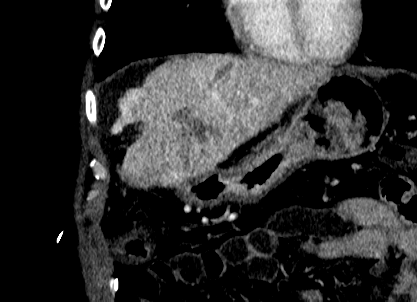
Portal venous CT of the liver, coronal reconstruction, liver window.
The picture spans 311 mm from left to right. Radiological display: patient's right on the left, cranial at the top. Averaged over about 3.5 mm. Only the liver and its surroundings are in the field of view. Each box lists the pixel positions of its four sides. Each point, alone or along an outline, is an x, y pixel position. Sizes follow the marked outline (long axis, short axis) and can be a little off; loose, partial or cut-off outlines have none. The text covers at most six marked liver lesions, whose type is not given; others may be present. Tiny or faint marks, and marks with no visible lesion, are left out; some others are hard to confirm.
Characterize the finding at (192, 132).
Hypoattenuating mass lesion in the liver. It measures about 85 HU against about 110 HU in the liver around it.
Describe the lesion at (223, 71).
Hypoattenuating lesion in the left hepatic lobe. Its attenuation is about 80 HU; the adjacent liver is about 115 HU.